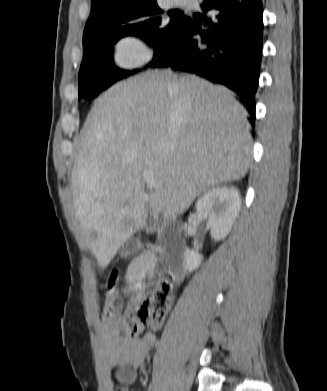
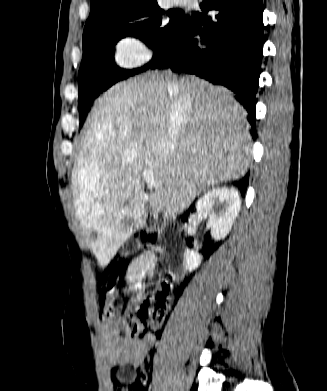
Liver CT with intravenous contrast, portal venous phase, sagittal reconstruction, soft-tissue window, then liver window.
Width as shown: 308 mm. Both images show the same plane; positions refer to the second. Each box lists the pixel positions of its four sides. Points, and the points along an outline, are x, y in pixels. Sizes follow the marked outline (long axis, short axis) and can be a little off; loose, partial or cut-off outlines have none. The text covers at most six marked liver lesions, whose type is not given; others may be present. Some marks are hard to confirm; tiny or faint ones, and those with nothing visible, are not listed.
{"findings": "This plane shows three marked liver lesions. (1) 14 by 10 mm oval hypoattenuating focal lesion in the liver, within left=121, top=217, right=135, bottom=226. (2) Hypoattenuating focal lesion, in the liver, at (94, 235). This plane passes near its edge. (3) Hypoattenuating lesion, 7 by 5 mm, in the liver, within left=123, top=200, right=128, bottom=205. Lesion 3 is too small to characterize.", "appearance": "Lesion 1 measures about 60 HU against about 95 HU in the liver around it.", "impression": "Multiple liver lesions, up to 1.4 cm here. All are hypoattenuating to the liver."}